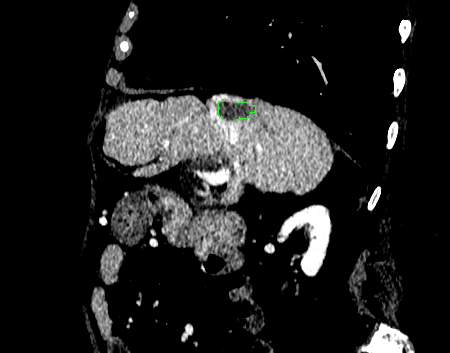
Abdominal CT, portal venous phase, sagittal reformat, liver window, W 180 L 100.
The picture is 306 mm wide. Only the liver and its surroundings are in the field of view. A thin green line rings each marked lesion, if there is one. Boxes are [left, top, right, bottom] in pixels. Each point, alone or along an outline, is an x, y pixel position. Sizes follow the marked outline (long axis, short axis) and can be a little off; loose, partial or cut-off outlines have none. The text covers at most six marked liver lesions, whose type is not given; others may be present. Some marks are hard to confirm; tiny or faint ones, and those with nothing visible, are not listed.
- Findings: This plane shows a hypoattenuating, poorly enhancing focal lesion in the right lobe, about 2.5 x 1.4 cm.
- Appearance: Its attenuation is about 60 HU; the adjacent liver is about 125 HU. It is well circumscribed.
- Impression: Hypoattenuating, poorly enhancing focal lesion, 2.5 cm, in the right lobe.